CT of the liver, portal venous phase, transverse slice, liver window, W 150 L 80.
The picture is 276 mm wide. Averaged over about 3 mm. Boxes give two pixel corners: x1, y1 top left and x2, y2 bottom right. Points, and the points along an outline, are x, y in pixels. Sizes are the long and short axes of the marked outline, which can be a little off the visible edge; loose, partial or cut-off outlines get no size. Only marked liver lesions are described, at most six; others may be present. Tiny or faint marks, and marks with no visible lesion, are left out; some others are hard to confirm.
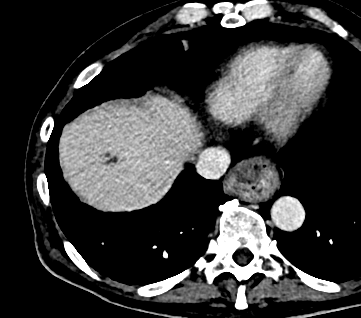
A hypoattenuating lesion is seen in the right lobe; it measures about 0.9 x 0.6 cm on this slice. Its outline runs through 107,153 112,157 115,157 116,160 114,162 107,162.